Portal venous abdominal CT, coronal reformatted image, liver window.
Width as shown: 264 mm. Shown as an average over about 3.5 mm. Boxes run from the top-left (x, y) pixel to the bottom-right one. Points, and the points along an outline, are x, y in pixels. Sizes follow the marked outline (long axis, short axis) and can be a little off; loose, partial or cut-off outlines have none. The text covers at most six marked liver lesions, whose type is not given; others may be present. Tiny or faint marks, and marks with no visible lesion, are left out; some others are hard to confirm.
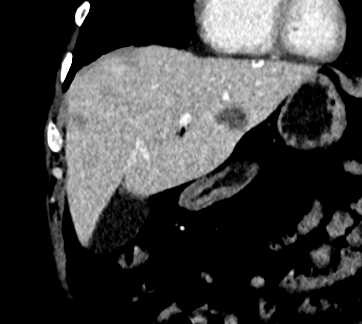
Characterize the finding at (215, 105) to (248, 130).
Ovoid hypoattenuating, poorly enhancing focal lesion in the left liver lobe, about 25 by 19 mm. Its attenuation is about 60 HU; the adjacent liver is about 105 HU.
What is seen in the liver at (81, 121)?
Hypoattenuating lesion in the right hepatic lobe. Only its margin lies in this plane.